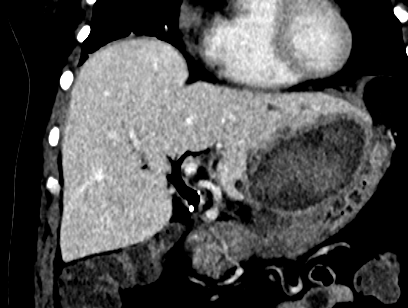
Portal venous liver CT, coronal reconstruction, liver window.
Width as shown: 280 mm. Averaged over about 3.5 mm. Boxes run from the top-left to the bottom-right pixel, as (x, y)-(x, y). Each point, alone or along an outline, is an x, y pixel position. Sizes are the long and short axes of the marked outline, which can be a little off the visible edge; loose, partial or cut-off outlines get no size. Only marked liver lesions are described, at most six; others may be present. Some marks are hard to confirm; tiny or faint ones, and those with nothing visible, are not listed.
This plane shows a hypoattenuating, poorly enhancing lesion in the left liver lobe, about 10.1 x 5.6 cm. It measures about 50 HU against about 110 HU in the liver around it. Location on the image: (236, 112)-(367, 210).